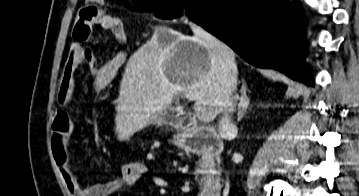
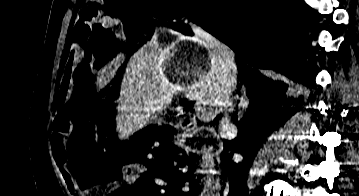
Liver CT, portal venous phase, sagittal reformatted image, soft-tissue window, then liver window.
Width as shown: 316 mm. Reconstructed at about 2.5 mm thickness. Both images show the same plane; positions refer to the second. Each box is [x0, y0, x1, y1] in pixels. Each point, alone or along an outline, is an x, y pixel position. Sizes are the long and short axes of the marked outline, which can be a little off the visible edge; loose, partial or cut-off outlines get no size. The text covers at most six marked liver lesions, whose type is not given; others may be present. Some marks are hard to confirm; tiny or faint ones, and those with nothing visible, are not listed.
FINDINGS: Poorly enhancing, hypoattenuating mass lesion in the liver, about 56 by 42 mm. It is hypoattenuating to the liver parenchyma by about 70 HU (50 versus 120 HU). It is well defined. Location on the image: [157, 30, 209, 85].
Impression: Poorly enhancing, hypoattenuating mass lesion in the liver, 5.6 cm on this plane.